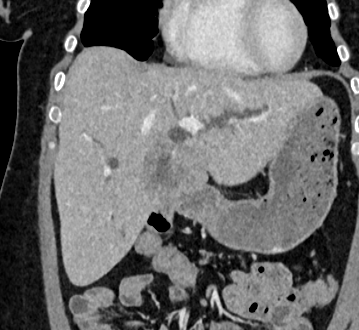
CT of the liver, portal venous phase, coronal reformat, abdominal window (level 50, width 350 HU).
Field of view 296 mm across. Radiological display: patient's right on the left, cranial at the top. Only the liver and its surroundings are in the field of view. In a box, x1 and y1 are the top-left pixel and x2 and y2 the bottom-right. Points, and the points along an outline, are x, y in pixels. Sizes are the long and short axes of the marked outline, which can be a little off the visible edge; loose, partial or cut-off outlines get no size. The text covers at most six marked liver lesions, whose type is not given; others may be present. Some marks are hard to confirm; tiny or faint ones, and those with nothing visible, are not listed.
{"findings": "This plane shows a hypoattenuating lesion in the liver.", "appearance": "It measures about 65 HU against about 90 HU in the liver around it. It is partially enhancing, ranging from about 25 to 95 HU.", "position": "(168, 166).", "impression": "Hypoattenuating lesion in the liver."}